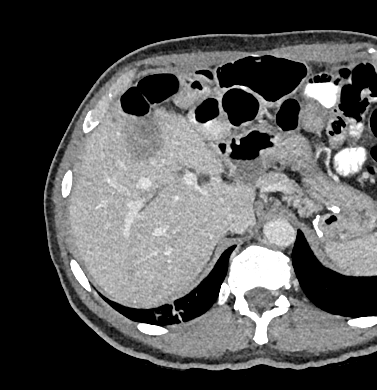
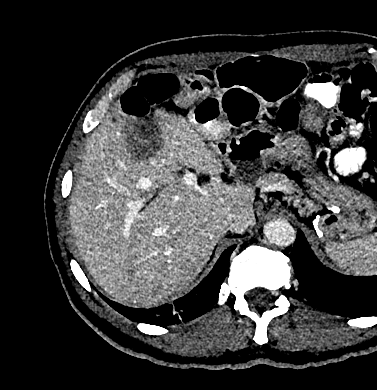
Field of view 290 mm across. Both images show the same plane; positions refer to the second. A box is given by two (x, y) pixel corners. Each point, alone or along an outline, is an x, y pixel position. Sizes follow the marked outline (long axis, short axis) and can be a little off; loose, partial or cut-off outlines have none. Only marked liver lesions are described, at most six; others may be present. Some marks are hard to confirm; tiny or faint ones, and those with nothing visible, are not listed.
Abdominal CT with intravenous contrast, portal venous phase, axial image, soft-tissue window, then liver window.
Description: A rounded hypoattenuating mass is seen mainly in the right lobe. This slice passes near its lower end. It measures about 60 HU against about 115 HU in the liver around it. It lies at (143, 137).
IMPRESSION: Rounded hypoattenuating mass mainly in the right lobe.